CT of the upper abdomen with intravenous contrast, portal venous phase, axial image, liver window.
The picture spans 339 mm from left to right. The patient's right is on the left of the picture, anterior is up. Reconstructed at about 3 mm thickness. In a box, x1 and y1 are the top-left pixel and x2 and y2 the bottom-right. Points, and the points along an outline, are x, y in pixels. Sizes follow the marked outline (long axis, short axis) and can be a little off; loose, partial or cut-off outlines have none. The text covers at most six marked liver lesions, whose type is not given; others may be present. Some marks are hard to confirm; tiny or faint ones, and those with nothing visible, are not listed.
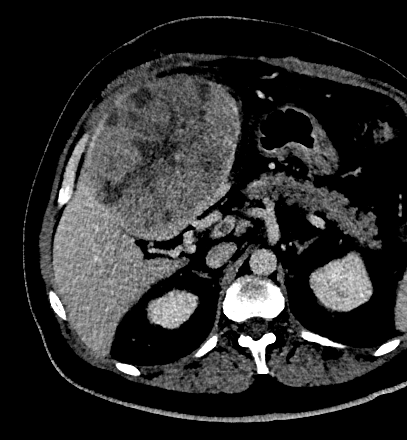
- Findings: There is a hypoattenuating lesion in the liver, measuring about 139 x 112 mm.
- Appearance: It measures about 60 HU against about 95 HU in the liver around it. It is partially enhancing, ranging from about 25 to 85 HU.
- Position: x1=88 y1=76 x2=237 y2=232.
- Impression: Hypoattenuating lesion in the liver, 13.9 cm on this slice.